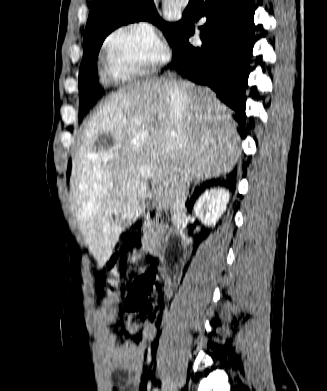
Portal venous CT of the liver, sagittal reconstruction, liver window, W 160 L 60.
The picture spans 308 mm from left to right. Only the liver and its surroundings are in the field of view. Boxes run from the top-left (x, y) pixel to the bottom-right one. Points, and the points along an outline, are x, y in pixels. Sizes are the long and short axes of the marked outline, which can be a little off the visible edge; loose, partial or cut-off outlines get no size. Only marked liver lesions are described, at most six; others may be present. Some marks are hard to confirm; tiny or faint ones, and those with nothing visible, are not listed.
{"findings": "This plane shows a rounded poorly enhancing, hypoattenuating focal lesion mostly in the left hepatic lobe, about 2.5 x 2.1 cm.", "appearance": "Its attenuation is about 60 HU; the adjacent liver is about 100 HU.", "position": "Its outline runs through 99,130 109,130 110,132 112,132 114,143 113,146 111,148 109,148 108,150 93,150 91,146 92,138 94,134 96,132 98,132.", "impression": "Rounded poorly enhancing, hypoattenuating focal lesion mostly in the left hepatic lobe, 2.5 cm on this plane."}